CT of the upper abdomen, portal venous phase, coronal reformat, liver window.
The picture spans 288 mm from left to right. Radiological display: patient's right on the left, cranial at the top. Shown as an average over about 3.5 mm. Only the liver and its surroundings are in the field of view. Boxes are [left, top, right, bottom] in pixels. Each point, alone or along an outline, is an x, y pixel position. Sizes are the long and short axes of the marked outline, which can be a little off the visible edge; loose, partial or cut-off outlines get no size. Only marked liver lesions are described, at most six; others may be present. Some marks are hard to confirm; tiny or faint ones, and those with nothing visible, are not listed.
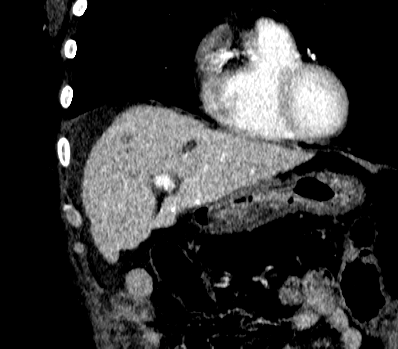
FINDINGS: Two focal liver lesions are marked on this plane. (1) Ovoid hypoattenuating focal lesion, 10 x 7 mm, in the liver, within [184, 140, 196, 150]. (2) Hypoattenuating focal lesion in the right liver lobe, at (128, 138). Lesion 1 is hypoattenuating to the liver parenchyma by about 65 HU (40 versus 105 HU). Its margin is well defined.
Impression: Two liver lesions, the largest 1.0 cm on this plane.